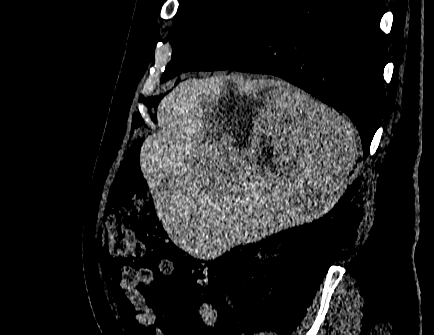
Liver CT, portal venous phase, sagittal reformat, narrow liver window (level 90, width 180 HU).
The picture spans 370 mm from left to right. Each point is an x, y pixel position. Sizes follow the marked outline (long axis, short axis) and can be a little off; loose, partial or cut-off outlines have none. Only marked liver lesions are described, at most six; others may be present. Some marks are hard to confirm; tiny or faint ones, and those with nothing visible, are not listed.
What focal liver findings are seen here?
This plane shows a large hypoattenuating mass lesion in the right lobe, abutting the liver capsule.
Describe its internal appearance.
It is hypoattenuating to the liver parenchyma by about 25 HU (70 versus 95 HU). It is partially enhancing, ranging from about 25 to 100 HU.
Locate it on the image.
It lies at (262, 139).